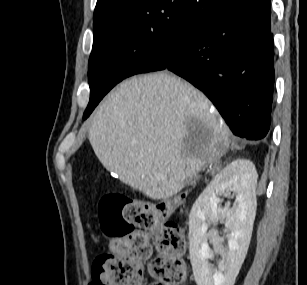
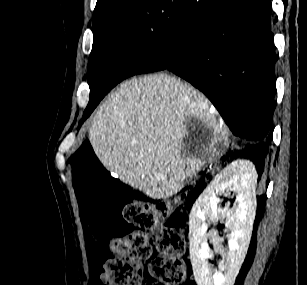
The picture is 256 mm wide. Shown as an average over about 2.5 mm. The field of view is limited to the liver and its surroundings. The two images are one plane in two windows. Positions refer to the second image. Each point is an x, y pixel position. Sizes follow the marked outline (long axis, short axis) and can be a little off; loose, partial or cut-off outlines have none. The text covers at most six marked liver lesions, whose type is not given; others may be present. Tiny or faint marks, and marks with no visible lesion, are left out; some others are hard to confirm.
CT abdomen, sagittal reformat, soft-tissue window, then liver window.
Findings: This plane shows two marked areas that join into one lesion outside it. (1a) 39 by 31 mm hypoattenuating part in the right lobe, toward the back, at (198, 137). (1b) Hypoattenuating part, 8 mm, in the right lobe, toward the back, at (220, 147). Part 1a measures about 45 HU against about 95 HU in the liver around it.